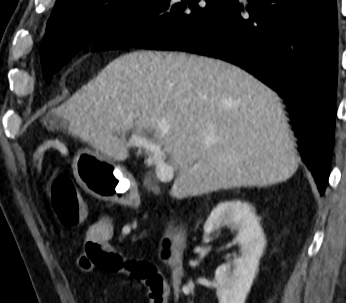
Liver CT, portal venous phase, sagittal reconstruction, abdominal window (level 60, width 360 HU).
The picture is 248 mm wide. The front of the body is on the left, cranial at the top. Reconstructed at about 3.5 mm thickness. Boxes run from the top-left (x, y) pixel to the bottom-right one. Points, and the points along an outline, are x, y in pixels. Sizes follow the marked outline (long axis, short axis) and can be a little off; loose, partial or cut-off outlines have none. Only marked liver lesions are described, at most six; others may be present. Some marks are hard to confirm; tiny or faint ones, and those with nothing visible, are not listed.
- Findings: This plane shows a hypoattenuating lesion in the liver, about 1.9 x 1.4 cm.
- Appearance: Its attenuation is about 10 HU; the adjacent liver is about 90 HU.
- Position: Its outline runs through 50,110 58,113 58,115 63,117 65,120 69,120 69,123 65,129 51,129 50,126 45,125 44,121.
- Impression: Hypoattenuating lesion in the liver, 1.9 cm on this plane.